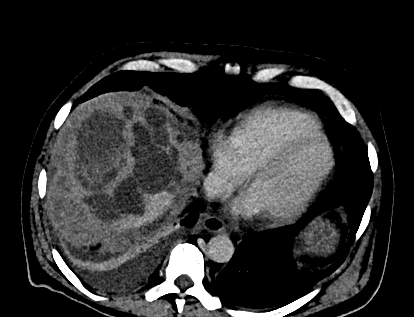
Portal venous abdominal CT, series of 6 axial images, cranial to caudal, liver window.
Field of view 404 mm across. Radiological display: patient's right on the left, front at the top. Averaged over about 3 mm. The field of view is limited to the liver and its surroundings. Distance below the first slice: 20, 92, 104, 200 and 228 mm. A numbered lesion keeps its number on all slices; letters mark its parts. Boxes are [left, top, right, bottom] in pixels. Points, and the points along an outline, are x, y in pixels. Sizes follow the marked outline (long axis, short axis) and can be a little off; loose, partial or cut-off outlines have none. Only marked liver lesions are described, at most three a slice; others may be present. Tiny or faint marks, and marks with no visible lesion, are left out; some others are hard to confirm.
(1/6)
One marked liver lesion appears as four separate parts on this slice. (1a) Large hypoattenuating part in the liver, at (100, 143). It is larger on the slices below. (1b) Hypoattenuating part in the left lobe, at (184, 133). This slice passes near its upper end. (1c) Hypoattenuating part, in the liver, at (128, 112). This slice passes near its upper end. Part 1a measures about 20 HU against about 55 HU in the liver around it. It could be a cluster of lesions or two adjacent lesions that have merged.
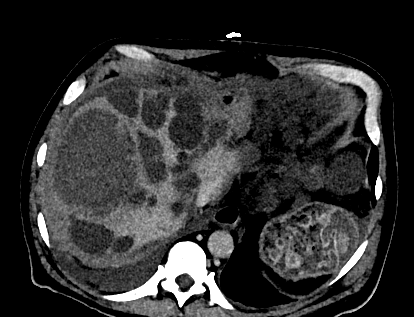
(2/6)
One marked liver lesion appears as three separate parts on this slice. (1a) Hypoattenuating part in the liver, 178 by 105 mm overall, within [55, 96, 225, 217]. (1b) Hypoattenuating part mostly in the left hepatic lobe, 76 by 37 mm overall, outline 115,78 126,78 136,83 139,103 146,94 151,96 160,92 167,94 170,102 170,109 167,115 168,120 157,128 151,128 144,122 138,113 134,115 129,115 115,108 103,95 97,92 97,90 103,83. (1c) 67 by 32 mm hypoattenuating part in the right hepatic lobe, within [68, 215, 133, 256]. Part 1a's attenuation is about 25 HU; the adjacent liver is about 60 HU. It may consist of adjoining lesions.
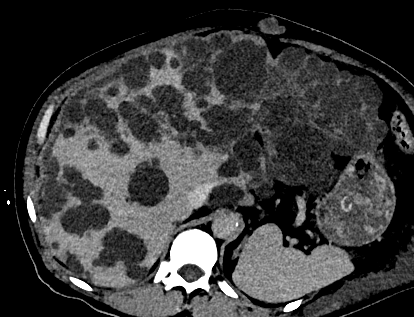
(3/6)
This slice shows eight marked areas, which belong to two liver lesions. (1a) Hypoattenuating part mainly in the left lobe, 313 by 147 mm overall, within [61, 33, 380, 192]. (1b) Lobulated hypoattenuating part, 86 by 56 mm overall, in the right lobe, within [40, 158, 109, 234]. (1c) Hypoattenuating part, 56 by 53 mm overall, in the right hepatic lobe, toward the back, within [92, 227, 146, 278]. Part 1a measures about 15 HU against about 70 HU in the liver around it. Its outline is notched, as when neighboring lesions touch.
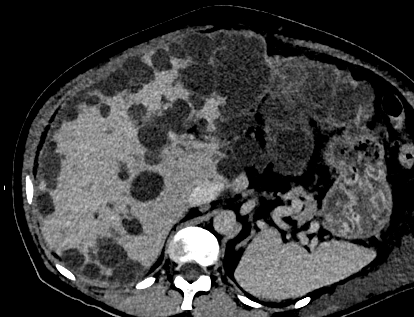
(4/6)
This slice shows 13 marked areas, which belong to three liver lesions. (1a) Large hypoattenuating part, mainly in the left lobe, at (233, 69). (1b) Hypoattenuating part in the right lobe, 80 by 51 mm overall, outline 112,229 119,231 120,242 127,255 141,268 141,273 132,279 120,282 112,270 105,267 102,279 89,280 83,274 77,274 63,259 64,251 74,249 89,261 97,239. (1c) Rounded hypoattenuating part, 36 by 30 mm, in the liver, within [130, 170, 163, 201]. Part 1a measures about 15 HU against about 75 HU in the liver around it. It could be a cluster of lesions or two adjacent lesions that have merged.
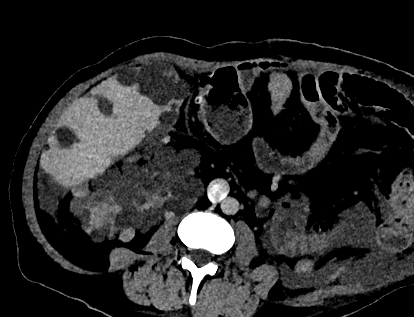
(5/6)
There are five marked areas on this slice; they are parts of four liver lesions. (1a) Large hypoattenuating part mainly in the left lobe, subcapsular, at (156, 80). This slice passes near its lower end. (2) 24 by 21 mm hypoattenuating focal lesion in the right lobe, within [55, 126, 77, 147]. (3) 22 by 14 mm ovoid hypoattenuating lesion mainly in the right lobe, within [97, 96, 112, 115]. Part 1a is hypoattenuating to the liver parenchyma by about 70 HU (10 versus 80 HU). It may consist of adjoining lesions.
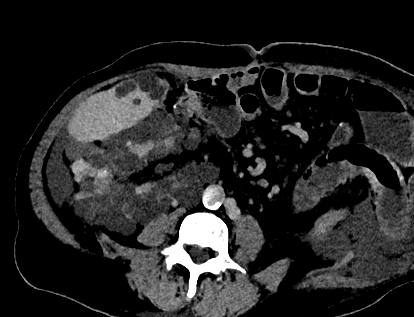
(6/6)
This slice shows three marked areas that join into one lesion outside it. (1a) Ovoid hypoattenuating part, in the liver, at (151, 85). It is larger on the slices above. (1b) Hypoattenuating part, in the liver, at (127, 87). This slice passes near its lower end. (1c) Hypoattenuating part, in the liver, at (136, 101). This slice passes near its lower end. Part 1a is hypoattenuating to the liver parenchyma by about 70 HU (15 versus 85 HU).
Conclusion: Marked liver lesions in both lobes; areas that are separate on one slice join above or below it.